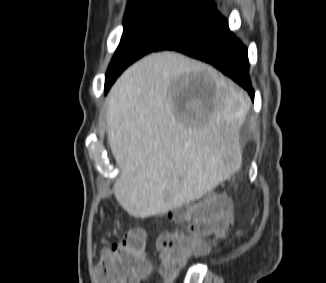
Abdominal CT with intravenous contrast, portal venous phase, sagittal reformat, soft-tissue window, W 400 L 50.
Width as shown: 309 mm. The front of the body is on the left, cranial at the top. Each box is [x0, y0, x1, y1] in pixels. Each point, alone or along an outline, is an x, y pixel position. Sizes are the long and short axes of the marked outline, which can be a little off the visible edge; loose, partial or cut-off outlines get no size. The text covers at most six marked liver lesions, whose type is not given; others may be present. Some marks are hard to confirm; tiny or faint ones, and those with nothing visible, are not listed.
FINDINGS: This plane shows two marked liver lesions. (1) Rounded hypoattenuating, poorly enhancing lesion, 5.9 x 5.0 cm, in the right lobe, within [167, 68, 217, 128]. (2) 1.8 x 1.1 cm ovoid hypoattenuating focal lesion in the right liver lobe, toward the back, within [223, 148, 234, 166]. Lesion 1 measures about 55 HU against about 105 HU in the liver around it.
Impression: Two liver lesions in the right lobe, the largest 5.9 cm on this plane.